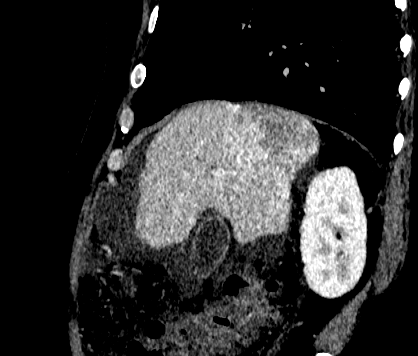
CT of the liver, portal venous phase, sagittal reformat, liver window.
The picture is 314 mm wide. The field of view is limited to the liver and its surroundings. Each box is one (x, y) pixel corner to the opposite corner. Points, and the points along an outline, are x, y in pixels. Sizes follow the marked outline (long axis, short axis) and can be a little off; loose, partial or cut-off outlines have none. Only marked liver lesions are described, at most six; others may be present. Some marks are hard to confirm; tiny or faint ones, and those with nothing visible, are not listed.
A large hypoattenuating lesion is seen in the right liver lobe, abutting the liver capsule. It measures about 95 HU against about 125 HU in the liver around it. It enhances unevenly, from about 65 to 135 HU. Position: (285, 137).